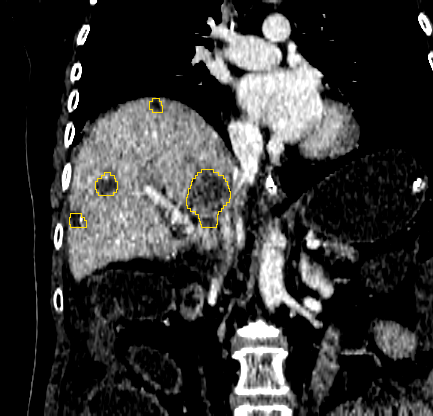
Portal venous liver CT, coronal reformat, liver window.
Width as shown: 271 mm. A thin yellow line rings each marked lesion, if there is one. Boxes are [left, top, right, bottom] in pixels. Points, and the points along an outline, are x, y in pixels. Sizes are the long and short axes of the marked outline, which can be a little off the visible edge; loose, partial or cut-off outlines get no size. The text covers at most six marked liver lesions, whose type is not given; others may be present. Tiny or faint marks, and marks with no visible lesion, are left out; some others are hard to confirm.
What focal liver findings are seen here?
Four focal liver lesions are marked on this plane. (1) 36 by 27 mm hypoattenuating lesion in the liver, at (209, 192). (2) 15 by 13 mm round poorly enhancing, hypoattenuating lesion in the right liver lobe, at (106, 186). (3) Hypoattenuating focal lesion, 11 by 9 mm, in the right liver lobe, at (76, 221). (4) Hypoattenuating focal lesion, 9 by 7 mm, in the right liver lobe, subcapsular, at (155, 105). Lesion 4 is too small to characterize.
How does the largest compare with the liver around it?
Lesion 1 is hypoattenuating to the liver parenchyma by about 55 HU (65 versus 120 HU). It enhances unevenly, from about 45 to 105 HU.